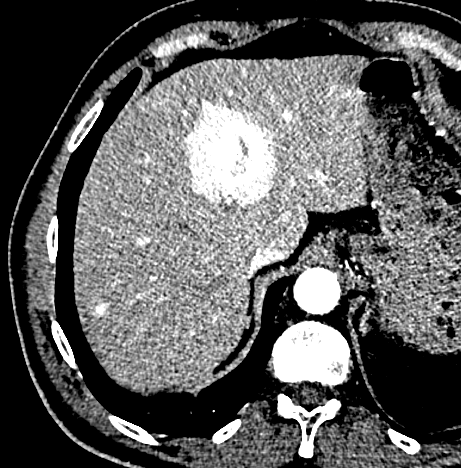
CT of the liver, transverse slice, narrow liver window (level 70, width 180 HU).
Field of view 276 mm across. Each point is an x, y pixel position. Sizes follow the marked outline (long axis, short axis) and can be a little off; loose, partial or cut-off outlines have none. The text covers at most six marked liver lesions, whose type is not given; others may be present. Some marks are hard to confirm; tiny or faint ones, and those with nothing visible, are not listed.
{"findings": "This slice shows two marked liver lesions. (1) Hyperattenuating mass, 63 x 51 mm, in the liver, at (228, 160). (2) 8 mm hyperattenuating lesion in the right lobe, at (101, 308). Lesion 2 is too small to characterize.", "appearance": "Lesion 1 is heterogeneous.", "impression": "Multiple liver lesions, up to 6.3 cm here."}